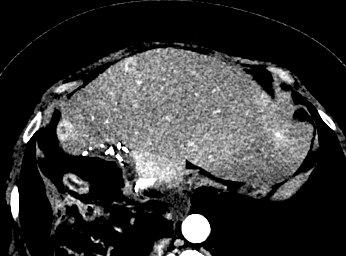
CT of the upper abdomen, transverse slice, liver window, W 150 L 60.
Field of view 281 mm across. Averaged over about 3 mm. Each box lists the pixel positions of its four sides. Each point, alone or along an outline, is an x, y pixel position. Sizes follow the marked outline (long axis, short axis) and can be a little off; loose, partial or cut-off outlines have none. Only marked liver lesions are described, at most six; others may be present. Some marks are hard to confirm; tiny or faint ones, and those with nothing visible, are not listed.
Findings: This slice shows two marked liver lesions. (1) Round hyperattenuating focal lesion, 17 x 15 mm, in the liver, within left=56, top=121, right=72, bottom=139. (2) 10 x 9 mm faintly hyperattenuating lesion in the liver, within left=125, top=60, right=135, bottom=70. Lesion 1 is hyperattenuating to the liver parenchyma by about 30 HU (95 versus 65 HU).
Conclusion: Two liver lesions, the largest 1.7 cm on this slice.